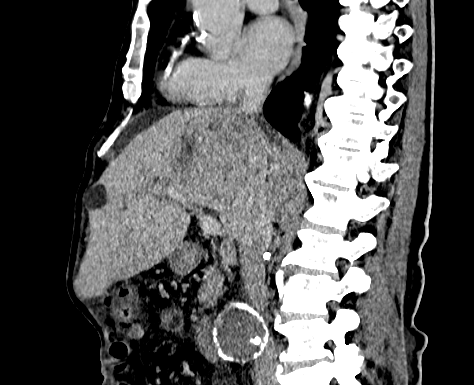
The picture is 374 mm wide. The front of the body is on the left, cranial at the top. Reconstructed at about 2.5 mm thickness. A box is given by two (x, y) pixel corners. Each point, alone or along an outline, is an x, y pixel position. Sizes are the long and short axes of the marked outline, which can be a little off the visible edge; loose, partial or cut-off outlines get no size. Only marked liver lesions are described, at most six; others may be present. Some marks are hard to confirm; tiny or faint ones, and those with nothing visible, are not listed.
CT of the upper abdomen, sagittal reformat, narrow liver window (level 60, width 160 HU).
Two marked liver lesions are seen on this plane. (1) Large lesion, in the left hepatic lobe, at (200, 146). (2) Hypoattenuating lesion, in the left lobe, at (99, 200).